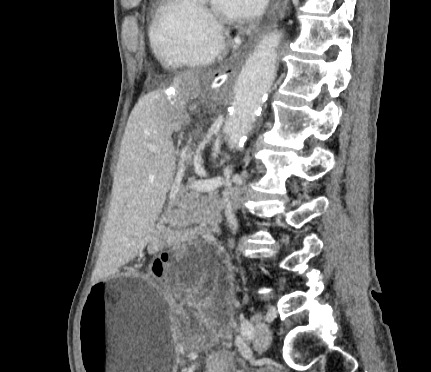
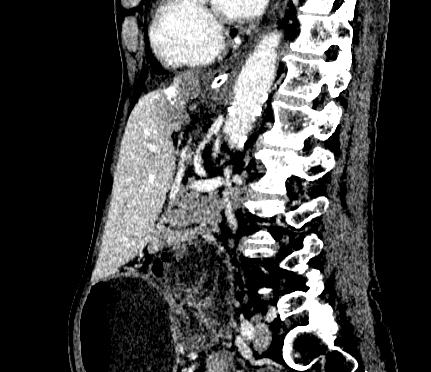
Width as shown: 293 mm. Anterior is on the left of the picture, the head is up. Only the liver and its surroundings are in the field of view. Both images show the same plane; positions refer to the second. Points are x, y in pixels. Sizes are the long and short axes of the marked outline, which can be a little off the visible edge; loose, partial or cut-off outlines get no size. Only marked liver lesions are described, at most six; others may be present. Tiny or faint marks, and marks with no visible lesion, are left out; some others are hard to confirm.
Portal venous liver CT, sagittal reformat, shown in an abdominal window and a narrow liver window.
{"findings": "A lobulated hypoattenuating lesion is seen mainly in the left lobe.", "appearance": "It measures about 85 HU against about 110 HU in the liver around it. Its outline is notched, as when neighboring lesions touch.", "position": "It lies at (173, 112).", "impression": "Lobulated hypoattenuating lesion mainly in the left lobe on this plane."}